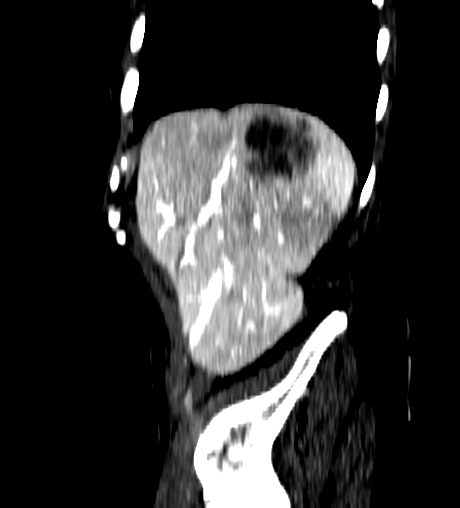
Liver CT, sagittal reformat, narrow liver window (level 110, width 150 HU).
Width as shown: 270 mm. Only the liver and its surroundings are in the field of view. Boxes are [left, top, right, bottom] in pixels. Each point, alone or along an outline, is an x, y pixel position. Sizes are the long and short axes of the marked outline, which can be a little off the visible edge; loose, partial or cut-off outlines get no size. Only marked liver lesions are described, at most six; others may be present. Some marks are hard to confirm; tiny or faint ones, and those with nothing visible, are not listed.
On this image: A hypoattenuating mass is seen in the right hepatic lobe; it measures about 4.7 x 4.5 cm on this plane. Its attenuation is about 60 HU; the adjacent liver is about 130 HU. Its attenuation is heterogeneous. Its edge follows 258,115 289,115 290,119 306,119 316,145 316,153 310,170 306,171 303,178 274,178 273,182 260,182 259,178 251,178 251,175 245,170 246,132 252,119 257,119.
IMPRESSION: Hypoattenuating mass in the right hepatic lobe, 4.7 cm on this plane.